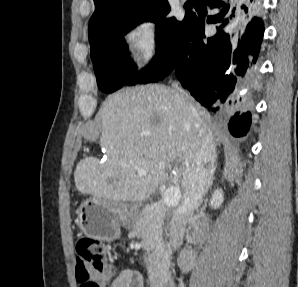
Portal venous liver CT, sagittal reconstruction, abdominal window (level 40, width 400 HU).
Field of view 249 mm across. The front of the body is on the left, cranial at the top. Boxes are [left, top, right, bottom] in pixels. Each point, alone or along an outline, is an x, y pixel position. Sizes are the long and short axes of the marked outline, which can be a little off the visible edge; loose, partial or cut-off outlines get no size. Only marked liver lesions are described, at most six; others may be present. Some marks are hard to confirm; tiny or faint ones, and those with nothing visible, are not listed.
On this image: At least two marked liver lesions are seen on this plane. (1) Rounded poorly enhancing, hypoattenuating lesion, 13 by 12 mm, in the liver, within [149, 112, 161, 126]. (2) Hypoattenuating lesion in the liver, at (113, 181). Lesion 1 measures about 50 HU against about 95 HU in the liver around it.
Conclusion: Multiple liver lesions.